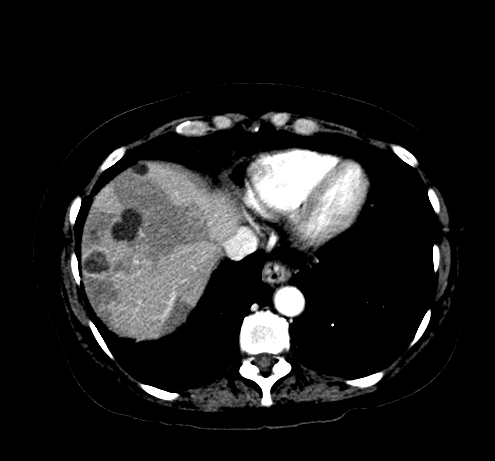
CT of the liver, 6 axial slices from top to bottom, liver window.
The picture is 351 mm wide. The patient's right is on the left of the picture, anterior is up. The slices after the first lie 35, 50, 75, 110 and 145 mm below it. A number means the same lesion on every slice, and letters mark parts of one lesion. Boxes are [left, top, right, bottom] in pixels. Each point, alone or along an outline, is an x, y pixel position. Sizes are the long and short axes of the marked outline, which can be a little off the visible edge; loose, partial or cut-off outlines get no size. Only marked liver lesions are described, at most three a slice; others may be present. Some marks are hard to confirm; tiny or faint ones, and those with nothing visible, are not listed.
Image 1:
This slice shows four marked areas, which belong to three liver lesions. (1a) Ovoid hypoattenuating part in the right hepatic lobe, at (127, 228). This slice passes near its upper end. (1b) Hypoattenuating part in the right hepatic lobe, at (97, 262). It is larger on the slices below. (2) 10 by 9 mm hypoattenuating lesion in the right lobe, anteriorly, subcapsular, within [134, 162, 147, 174]. Part 1a measures about 10 HU against about 80 HU in the liver around it. Its margin is well defined.
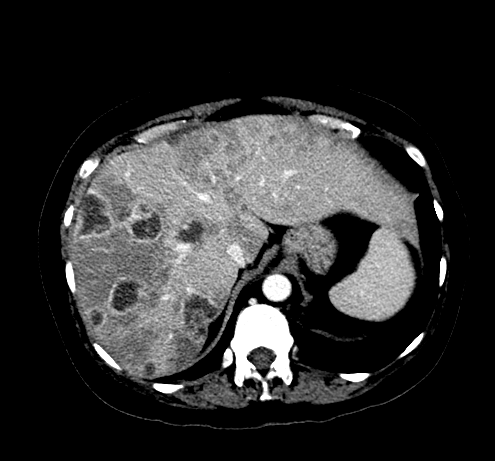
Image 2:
This slice shows eight marked areas, which belong to four liver lesions. (1a) Large hypoattenuating part, in the right liver lobe, at (147, 264). (1b) Hypoattenuating part in the right liver lobe, 63 by 30 mm overall, within [77, 195, 164, 240]. (3) Lobulated hypoattenuating mass lesion, 41 by 26 mm overall, mainly in the right lobe, abutting the liver capsule, within [175, 295, 217, 350].
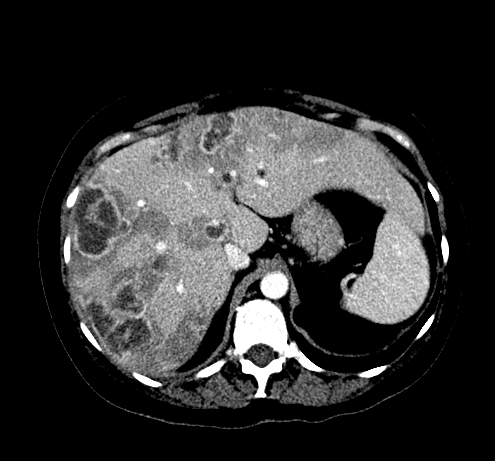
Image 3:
There are at least nine marked areas on this slice; they are parts of at least five liver lesions. (1a) Hypoattenuating part, 79 by 51 mm overall, in the right liver lobe, outline 156,255 164,255 167,265 159,273 159,281 155,289 142,298 141,309 136,315 146,323 152,337 141,348 115,355 108,349 94,327 87,308 91,303 98,303 108,309 119,273 143,266. (1b) Lobulated hypoattenuating part in the right hepatic lobe, 71 by 47 mm overall, within [70, 189, 169, 254]. (1c) Hypoattenuating part, 33 by 23 mm, in the right lobe, within [179, 216, 223, 249]. Part 1a is hypoattenuating to the liver parenchyma by about 45 HU (50 versus 95 HU). Its attenuation is heterogeneous, from about 20 to 95 HU.
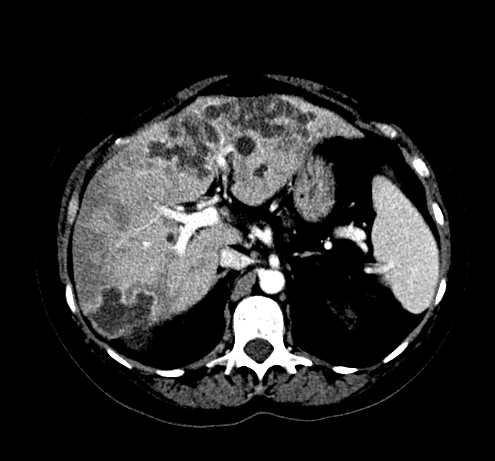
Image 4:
There are at least six marked areas on this slice; they are parts of at least five liver lesions. (4) Large hypoattenuating mass, mostly in the left hepatic lobe, abutting the liver capsule, at (190, 139). (1a) Large hypoattenuating part, in the right lobe, at (128, 317). (1b) Hypoattenuating part, in the right liver lobe, at (99, 198). Lesion 4's attenuation is about 55 HU; the adjacent liver is about 100 HU. It is heterogeneous, ranging from about 20 to 110 HU.
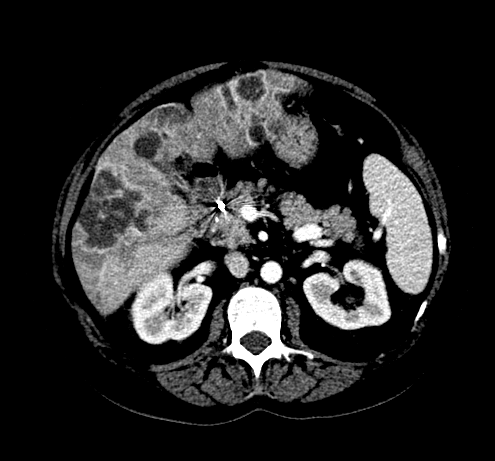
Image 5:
There are at least eight marked areas on this slice; they are parts of at least three liver lesions. (1) Hypoattenuating mass, 66 by 53 mm, in the right liver lobe, subcapsular, within [78, 170, 154, 259]. (4a) Hypoattenuating part in the left lobe, subcapsular, at (252, 88). (4b) 27 by 18 mm oval hypoattenuating part in the liver, within [154, 102, 191, 126]. Lesion 1 measures about 35 HU against about 95 HU in the liver around it. It is heterogeneous, ranging from about 15 to 95 HU.
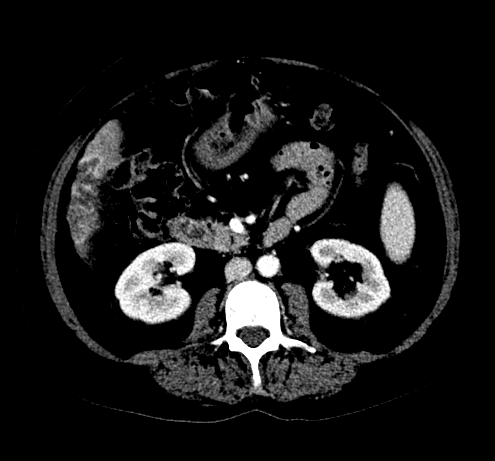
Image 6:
(1) This slice shows a mass in the right lobe, subcapsular. This slice passes near its lower end. It is heterogeneous, ranging from about 20 to 90 HU. Location on the image: (85, 192).
IMPRESSION: More than 15 liver lesions are marked in the scan in both lobes.